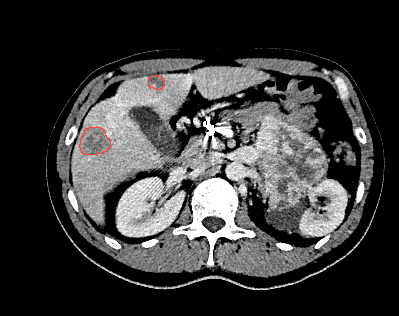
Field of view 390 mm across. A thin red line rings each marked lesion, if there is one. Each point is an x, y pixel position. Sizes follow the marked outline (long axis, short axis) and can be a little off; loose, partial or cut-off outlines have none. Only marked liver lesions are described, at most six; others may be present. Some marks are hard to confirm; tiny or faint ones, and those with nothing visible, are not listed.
Portal venous abdominal CT, transverse slice, liver window, W 160 L 60.
Findings: Two focal liver lesions are marked on this slice. (1) 29 x 26 mm round hypoattenuating focal lesion in the right liver lobe, at (94, 141). (2) 15 x 12 mm ovoid poorly enhancing, hypoattenuating lesion in the liver, at (157, 82). Lesion 1 is hypoattenuating to the liver parenchyma by about 25 HU (65 versus 90 HU).
Summary: Two liver lesions, the largest 2.9 cm on this slice.